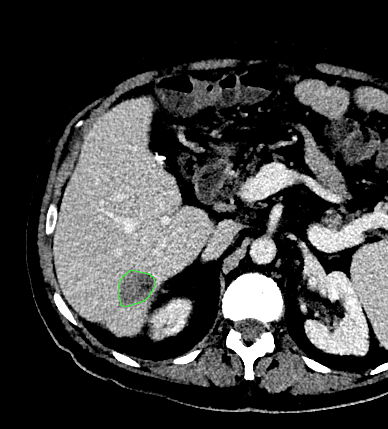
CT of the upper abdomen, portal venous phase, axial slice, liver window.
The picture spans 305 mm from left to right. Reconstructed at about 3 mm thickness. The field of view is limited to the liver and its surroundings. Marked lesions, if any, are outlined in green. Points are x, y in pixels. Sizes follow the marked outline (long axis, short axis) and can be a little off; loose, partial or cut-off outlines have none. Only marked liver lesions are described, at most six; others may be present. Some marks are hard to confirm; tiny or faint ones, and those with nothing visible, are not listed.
On this image: This slice shows an oval poorly enhancing, hypoattenuating mass lesion in the right hepatic lobe, posteriorly, about 3.2 x 2.4 cm. It measures about 40 HU against about 75 HU in the liver around it.
Conclusion: Oval poorly enhancing, hypoattenuating mass lesion in the right hepatic lobe, 3.2 cm on this slice.